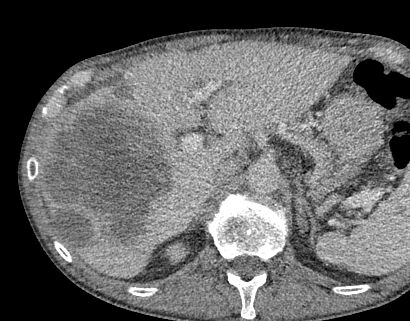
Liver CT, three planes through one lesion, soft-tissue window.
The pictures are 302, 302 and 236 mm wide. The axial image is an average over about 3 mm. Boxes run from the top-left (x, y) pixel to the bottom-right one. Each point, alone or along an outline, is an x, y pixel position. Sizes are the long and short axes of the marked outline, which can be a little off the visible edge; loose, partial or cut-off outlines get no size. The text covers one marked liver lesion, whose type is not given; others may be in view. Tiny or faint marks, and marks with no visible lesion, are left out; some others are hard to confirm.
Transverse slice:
Round hypoattenuating focal lesion in the right liver lobe, anteriorly, about 1.6 x 1.4 cm. Its attenuation is about 45 HU; the adjacent liver is about 85 HU. Its outline runs through 118,80 124,80 130,86 131,93 128,98 118,99 114,95 113,85.
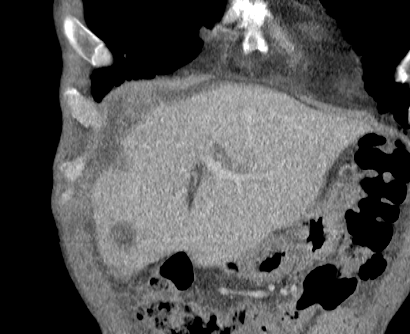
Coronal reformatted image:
1.3 x 1.2 cm. Its edge follows 119,155 125,155 128,160 128,167 126,170 118,170 114,167 114,160.
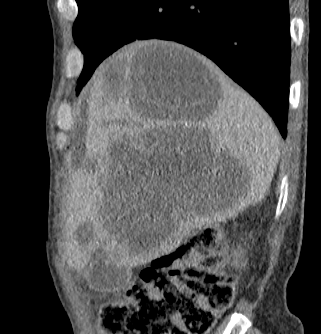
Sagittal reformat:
It lies at (89, 163).
Impression: Round hypoattenuating focal lesion in the right liver lobe.